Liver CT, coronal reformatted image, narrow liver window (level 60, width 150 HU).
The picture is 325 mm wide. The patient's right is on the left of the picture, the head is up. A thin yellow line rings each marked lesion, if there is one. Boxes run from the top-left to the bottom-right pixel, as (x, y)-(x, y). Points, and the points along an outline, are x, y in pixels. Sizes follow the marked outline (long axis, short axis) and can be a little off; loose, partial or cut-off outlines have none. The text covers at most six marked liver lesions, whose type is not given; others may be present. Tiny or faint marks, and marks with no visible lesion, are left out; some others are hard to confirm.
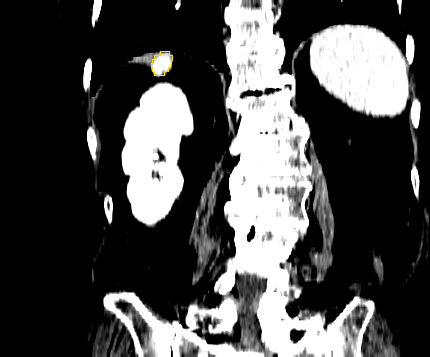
A lesion is seen in the right lobe; it measures about 19 x 13 mm on this plane.